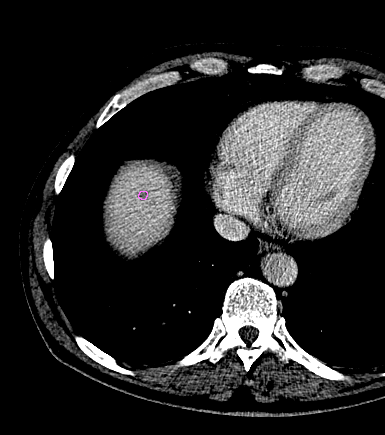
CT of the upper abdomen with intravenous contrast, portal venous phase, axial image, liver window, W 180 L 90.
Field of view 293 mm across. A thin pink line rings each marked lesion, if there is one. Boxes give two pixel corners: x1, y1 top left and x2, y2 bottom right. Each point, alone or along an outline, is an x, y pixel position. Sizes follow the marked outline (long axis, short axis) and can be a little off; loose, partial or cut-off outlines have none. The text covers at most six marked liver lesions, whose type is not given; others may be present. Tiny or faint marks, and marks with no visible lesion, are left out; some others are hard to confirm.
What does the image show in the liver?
Hypoattenuating lesion in the right lobe, about 0.6 cm. It is too small to characterize.